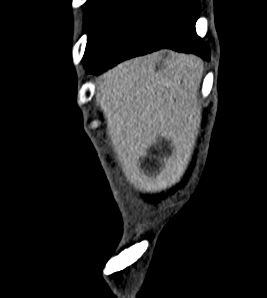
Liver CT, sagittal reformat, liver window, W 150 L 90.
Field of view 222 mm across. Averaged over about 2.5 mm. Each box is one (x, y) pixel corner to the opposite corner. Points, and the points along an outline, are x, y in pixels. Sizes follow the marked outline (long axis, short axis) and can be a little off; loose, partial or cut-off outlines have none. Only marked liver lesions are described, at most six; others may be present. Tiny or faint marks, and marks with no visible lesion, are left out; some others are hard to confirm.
- Findings: This plane shows two marked liver lesions. (1) Oval hypoattenuating lesion, 3.6 x 2.0 cm, in the right hepatic lobe, within (139, 136) to (173, 176). (2) Hypoattenuating lesion, in the right liver lobe, at (164, 56). This plane passes near its edge.
- Appearance: Lesion 1's attenuation is about 50 HU; the adjacent liver is about 100 HU.
- Impression: Two liver lesions in the right lobe, the largest 3.6 cm on this plane.